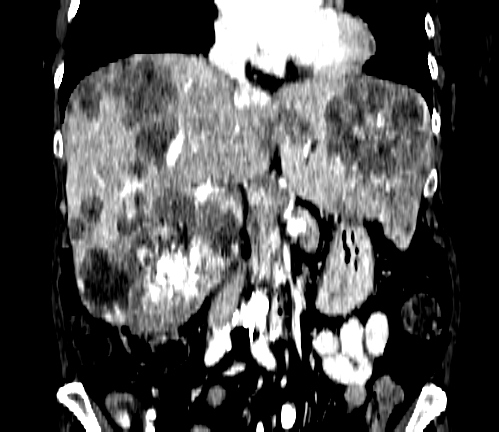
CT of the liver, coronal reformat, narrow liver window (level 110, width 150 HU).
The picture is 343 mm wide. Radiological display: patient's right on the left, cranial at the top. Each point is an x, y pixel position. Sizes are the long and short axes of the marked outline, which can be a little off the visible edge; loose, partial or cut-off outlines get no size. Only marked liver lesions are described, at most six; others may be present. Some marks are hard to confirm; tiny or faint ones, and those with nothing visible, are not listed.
- Findings: This plane shows five marked areas, which belong to two liver lesions. (1a) Large heterogeneous part, mainly in the right lobe, at (173, 249). (1b) Large lobulated hypoattenuating part, in the left hepatic lobe, at (385, 128). (1c) Large hypoattenuating part mostly in the right hepatic lobe, at (142, 90). (1d) Lobulated hypoattenuating part, mainly in the left lobe, at (285, 123). (2) Lobulated hypoattenuating lesion in the right liver lobe, 34 x 16 mm overall, at (91, 210).
- Appearance: Part 1a contains markedly hyperattenuating material (over 300 HU).
- Impression: Multiple liver lesions in both lobes.